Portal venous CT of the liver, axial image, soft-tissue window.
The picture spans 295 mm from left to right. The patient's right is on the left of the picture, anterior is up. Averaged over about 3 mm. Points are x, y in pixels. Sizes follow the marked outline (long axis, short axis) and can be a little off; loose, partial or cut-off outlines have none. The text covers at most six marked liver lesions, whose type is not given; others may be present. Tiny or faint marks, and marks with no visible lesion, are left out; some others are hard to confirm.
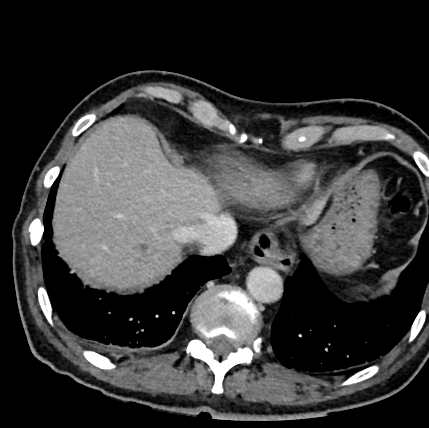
Findings: Hypoattenuating focal lesion in the right hepatic lobe, about 6 mm. At this size it is too small to characterize. Position: (143, 247).
Impression: Hypoattenuating focal lesion, 6 mm, in the right hepatic lobe.